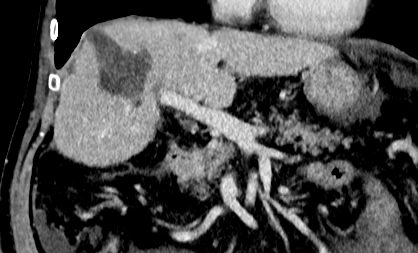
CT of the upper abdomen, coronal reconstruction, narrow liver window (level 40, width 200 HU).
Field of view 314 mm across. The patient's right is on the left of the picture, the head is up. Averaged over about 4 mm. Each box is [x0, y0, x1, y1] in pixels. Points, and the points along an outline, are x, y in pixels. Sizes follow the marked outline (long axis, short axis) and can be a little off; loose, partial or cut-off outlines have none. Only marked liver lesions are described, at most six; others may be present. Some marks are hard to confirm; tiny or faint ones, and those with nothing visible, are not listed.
On this image: A lobulated hypoattenuating lesion is seen in the right lobe; it measures about 66 x 44 mm overall on this plane. It is hypoattenuating to the liver parenchyma by about 55 HU (10 versus 65 HU). It may consist of adjoining lesions. Its margin is well defined. Outline: 94,31 101,33 124,51 136,52 140,49 145,49 148,53 150,57 150,68 143,84 143,90 140,95 141,102 138,106 135,106 131,99 125,96 111,94 100,87 100,64 95,45 90,39 90,35.
Conclusion: Lobulated hypoattenuating lesion, 6.6 cm, in the right lobe.